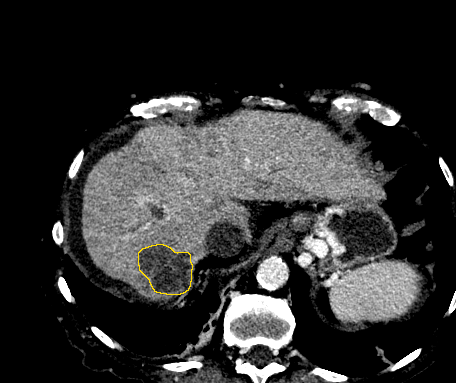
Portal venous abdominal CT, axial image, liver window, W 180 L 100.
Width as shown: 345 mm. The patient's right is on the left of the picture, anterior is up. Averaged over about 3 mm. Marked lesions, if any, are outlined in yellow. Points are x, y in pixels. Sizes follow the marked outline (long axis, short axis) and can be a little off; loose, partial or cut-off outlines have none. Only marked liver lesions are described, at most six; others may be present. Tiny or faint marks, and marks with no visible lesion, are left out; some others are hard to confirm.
On this image: There is a poorly enhancing, hypoattenuating lesion in the right lobe, toward the back, measuring about 46 by 37 mm. It is hypoattenuating to the liver parenchyma by about 45 HU (55 versus 100 HU).
Impression: Poorly enhancing, hypoattenuating lesion, 4.6 cm, in the right lobe.